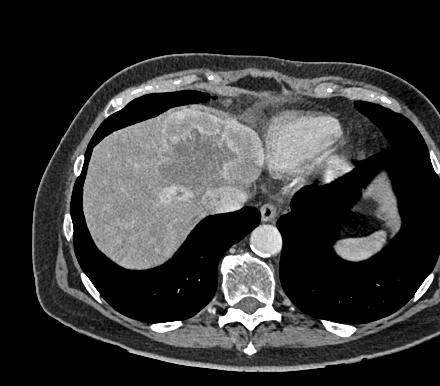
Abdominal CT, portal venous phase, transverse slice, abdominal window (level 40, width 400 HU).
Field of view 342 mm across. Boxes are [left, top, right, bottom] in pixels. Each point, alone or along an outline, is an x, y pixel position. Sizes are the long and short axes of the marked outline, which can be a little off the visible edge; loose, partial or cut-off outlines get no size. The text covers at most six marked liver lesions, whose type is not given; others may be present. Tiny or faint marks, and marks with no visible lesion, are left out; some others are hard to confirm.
- Findings: A large heterogeneously enhancing lesion is seen in the liver.
- Appearance: It is partially enhancing, ranging from about 30 to 120 HU.
- Position: It lies at (204, 152).
- Impression: Large heterogeneously enhancing lesion in the liver.